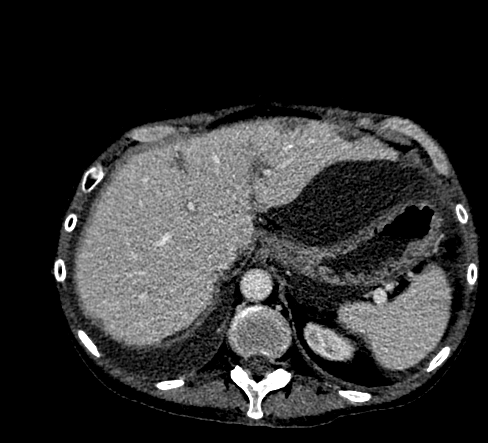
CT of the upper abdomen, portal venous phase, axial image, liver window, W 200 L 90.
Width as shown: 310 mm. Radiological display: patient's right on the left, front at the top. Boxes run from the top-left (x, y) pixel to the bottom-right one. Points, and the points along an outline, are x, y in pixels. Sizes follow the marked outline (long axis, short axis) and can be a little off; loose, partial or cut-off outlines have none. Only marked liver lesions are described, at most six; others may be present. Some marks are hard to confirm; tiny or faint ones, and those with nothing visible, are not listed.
- Findings: Two focal liver lesions are marked on this slice. (1) 13 x 7 mm hypoattenuating, poorly enhancing lesion in the left hepatic lobe, within (281, 117) to (300, 127). (2) Hypoattenuating lesion in the left lobe, at (347, 136). It is larger on the slices below.
- Appearance: Lesion 1's attenuation is about 60 HU; the adjacent liver is about 105 HU.
- Impression: Two liver lesions in the left lobe, the largest 1.3 cm on this slice.